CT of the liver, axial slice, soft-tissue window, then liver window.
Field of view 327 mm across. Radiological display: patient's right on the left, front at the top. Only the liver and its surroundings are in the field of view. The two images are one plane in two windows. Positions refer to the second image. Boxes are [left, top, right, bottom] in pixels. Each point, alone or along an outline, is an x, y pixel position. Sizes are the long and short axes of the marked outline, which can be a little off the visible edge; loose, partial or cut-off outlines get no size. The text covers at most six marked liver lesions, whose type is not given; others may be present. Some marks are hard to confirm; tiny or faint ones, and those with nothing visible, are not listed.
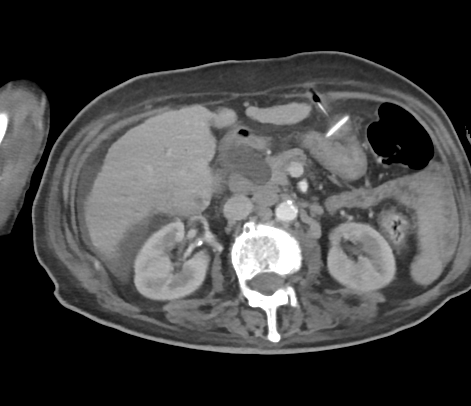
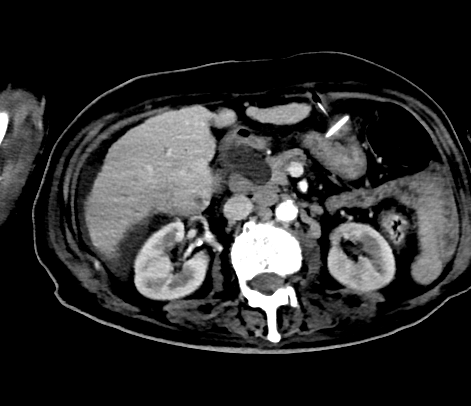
Findings: Hypoattenuating focal lesion in the right lobe, about 8 x 6 mm. At this size it is too small to characterize. Its outline runs through 196,196 202,198 203,203 201,205 195,203 194,198.
Summary: Hypoattenuating focal lesion in the right lobe, 8 mm on this slice.